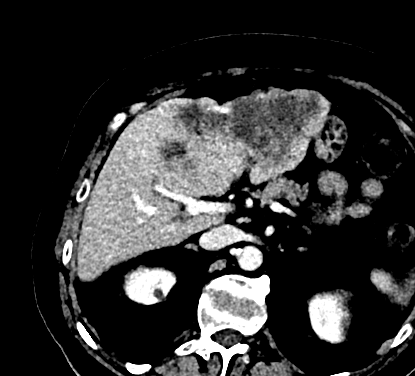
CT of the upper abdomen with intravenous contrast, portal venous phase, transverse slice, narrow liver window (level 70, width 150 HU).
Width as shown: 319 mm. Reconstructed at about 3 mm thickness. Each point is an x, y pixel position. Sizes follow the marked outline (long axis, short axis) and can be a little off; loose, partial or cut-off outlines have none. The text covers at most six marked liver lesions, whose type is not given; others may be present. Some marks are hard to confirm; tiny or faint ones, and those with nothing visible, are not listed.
FINDINGS: There is a large hypoattenuating mass lesion in the left hepatic lobe. It is hypoattenuating to the liver parenchyma by about 50 HU (50 versus 100 HU). It enhances only in part, measuring from about 25 to 90 HU. It may consist of adjoining lesions. Position: (271, 128).
Summary: Large hypoattenuating mass lesion in the left hepatic lobe.